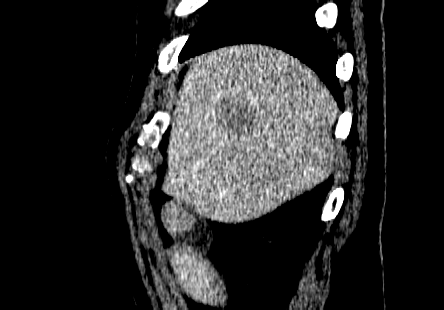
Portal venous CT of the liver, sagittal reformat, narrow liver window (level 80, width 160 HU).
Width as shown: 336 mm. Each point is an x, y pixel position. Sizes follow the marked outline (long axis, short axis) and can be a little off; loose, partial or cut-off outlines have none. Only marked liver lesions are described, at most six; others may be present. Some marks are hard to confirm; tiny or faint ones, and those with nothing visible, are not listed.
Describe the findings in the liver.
This plane shows a round hypoattenuating mass in the right lobe, about 3.3 x 2.8 cm.
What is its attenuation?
It is hypoattenuating to the liver parenchyma by about 25 HU (75 versus 100 HU).